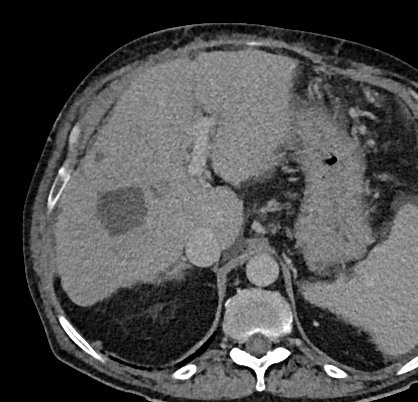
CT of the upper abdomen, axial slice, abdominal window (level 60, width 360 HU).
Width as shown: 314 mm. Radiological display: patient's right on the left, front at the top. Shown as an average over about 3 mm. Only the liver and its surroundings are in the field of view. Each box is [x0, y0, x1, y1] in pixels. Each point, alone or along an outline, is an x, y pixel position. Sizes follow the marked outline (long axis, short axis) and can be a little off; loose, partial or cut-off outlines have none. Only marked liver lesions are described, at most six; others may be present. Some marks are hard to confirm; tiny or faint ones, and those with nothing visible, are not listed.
{"findings": "Two focal liver lesions are marked on this slice. (1) 42 by 39 mm rounded hypoattenuating lesion in the right liver lobe, outline 129,187 139,188 143,193 143,199 146,207 146,215 144,221 141,225 125,233 110,235 96,216 96,206 98,199 101,194 107,191. (2) Hypoattenuating lesion, 8 mm, in the right lobe, outline 97,152 103,154 102,159 99,161 95,160 95,154. Lesion 2 is too small to characterize.", "appearance": "Lesion 1's attenuation is about 10 HU; the adjacent liver is about 60 HU.", "impression": "Two liver lesions in the right lobe, the largest 4.2 cm on this slice."}